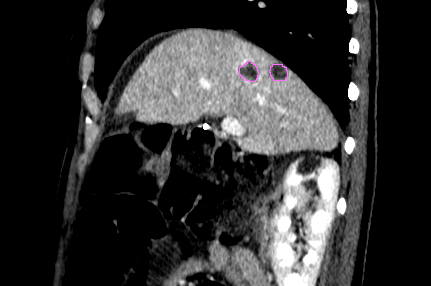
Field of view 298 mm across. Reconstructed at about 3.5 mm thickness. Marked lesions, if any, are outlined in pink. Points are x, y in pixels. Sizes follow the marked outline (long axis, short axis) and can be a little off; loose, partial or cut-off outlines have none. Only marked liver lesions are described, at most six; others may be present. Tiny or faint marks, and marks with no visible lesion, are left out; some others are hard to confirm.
Liver CT, portal venous phase, sagittal reformatted image, liver window.
Two marked liver lesions are seen on this plane. (1) Round poorly enhancing, hypoattenuating lesion, 1.3 x 1.2 cm, in the liver, at (249, 71). (2) Hypoattenuating, poorly enhancing focal lesion, 1.2 x 1.1 cm, in the right liver lobe, posteriorly, abutting the liver capsule, at (278, 72). Lesion 1's attenuation is about 55 HU; the adjacent liver is about 135 HU. It is well circumscribed.